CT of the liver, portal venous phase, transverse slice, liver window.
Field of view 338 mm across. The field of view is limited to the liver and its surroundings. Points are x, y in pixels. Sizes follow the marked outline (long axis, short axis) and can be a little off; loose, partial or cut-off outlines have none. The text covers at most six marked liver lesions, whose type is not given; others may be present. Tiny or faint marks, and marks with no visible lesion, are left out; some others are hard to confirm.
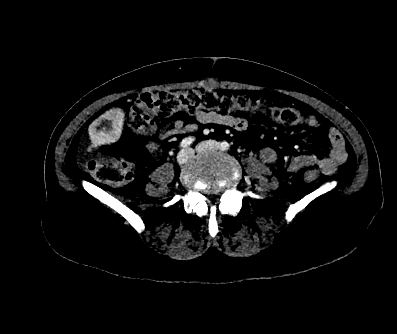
On this image: This slice shows a lesion in the right hepatic lobe, toward the front. It is larger on the slices above. Location on the image: (103, 129).
IMPRESSION: Lesion in the right hepatic lobe.